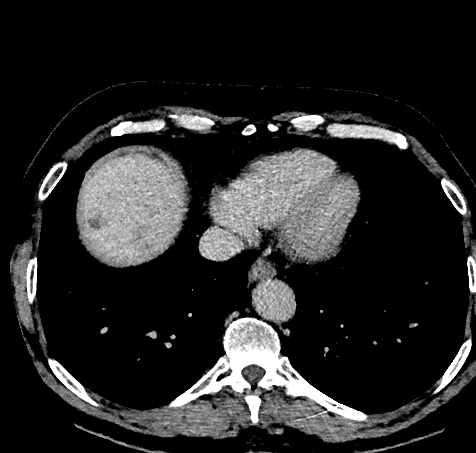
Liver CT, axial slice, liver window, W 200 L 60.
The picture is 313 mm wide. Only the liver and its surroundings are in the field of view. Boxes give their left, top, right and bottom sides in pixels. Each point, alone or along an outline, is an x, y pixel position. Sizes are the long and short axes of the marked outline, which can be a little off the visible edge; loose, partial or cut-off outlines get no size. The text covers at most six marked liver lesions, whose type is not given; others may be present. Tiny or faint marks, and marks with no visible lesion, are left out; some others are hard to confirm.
Findings: Round hypoattenuating focal lesion in the right liver lobe, about 12 x 10 mm. Its attenuation is about 55 HU; the adjacent liver is about 95 HU. It lies within left=88, top=214, right=105, bottom=228.
Impression: Round hypoattenuating focal lesion in the right liver lobe, 1.2 cm on this slice.